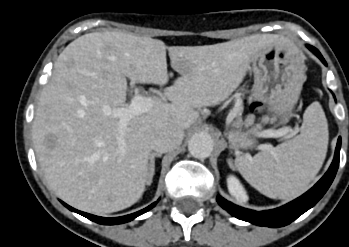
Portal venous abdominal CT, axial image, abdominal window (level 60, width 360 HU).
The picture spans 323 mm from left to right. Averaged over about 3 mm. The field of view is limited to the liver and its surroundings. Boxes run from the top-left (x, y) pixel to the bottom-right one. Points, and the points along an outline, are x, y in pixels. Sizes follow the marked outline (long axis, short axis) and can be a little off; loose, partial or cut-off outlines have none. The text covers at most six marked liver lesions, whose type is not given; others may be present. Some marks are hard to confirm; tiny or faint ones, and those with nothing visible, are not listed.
On this image: This slice shows at least four marked liver lesions. (1) Ovoid hypoattenuating lesion, 20 x 15 mm, in the left liver lobe, subcapsular, within (174, 58) to (192, 75). (2) Round hypoattenuating focal lesion, 16 x 14 mm, in the right lobe, within (43, 133) to (57, 149). (3) Hypoattenuating focal lesion in the liver, at (107, 48). It is larger on the slices below. (4) Hypoattenuating lesion, in the right hepatic lobe, toward the front, at (69, 85). This slice passes near its upper end. Lesion 1's attenuation is about 80 HU; the adjacent liver is about 110 HU.
Summary: Multiple liver lesions in both lobes, up to 2.0 cm here. All are hypoattenuating to the liver.